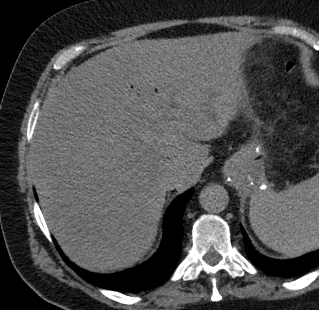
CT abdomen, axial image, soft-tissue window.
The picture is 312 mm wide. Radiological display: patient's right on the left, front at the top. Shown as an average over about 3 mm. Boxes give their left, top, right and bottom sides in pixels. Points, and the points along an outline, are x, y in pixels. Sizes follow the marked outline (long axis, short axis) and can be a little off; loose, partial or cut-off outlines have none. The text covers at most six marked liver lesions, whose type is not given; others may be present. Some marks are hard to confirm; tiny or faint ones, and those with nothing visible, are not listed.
Findings: This slice shows a focal lesion in the left lobe. This slice passes near its upper end. Location on the image: (210, 114).
IMPRESSION: Focal lesion in the left lobe.